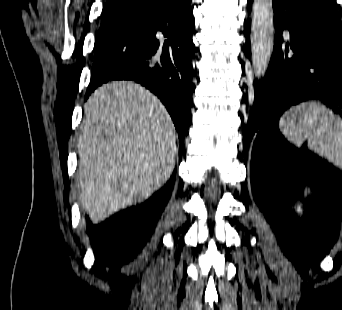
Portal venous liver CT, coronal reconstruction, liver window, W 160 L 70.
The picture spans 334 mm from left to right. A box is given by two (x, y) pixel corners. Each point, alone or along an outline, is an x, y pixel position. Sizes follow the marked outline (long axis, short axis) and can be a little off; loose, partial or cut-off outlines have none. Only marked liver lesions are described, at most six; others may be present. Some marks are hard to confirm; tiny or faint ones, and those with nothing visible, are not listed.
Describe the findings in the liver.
A hypoattenuating lesion is seen in the right hepatic lobe. Only its margin lies in this plane.
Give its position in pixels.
Location on the image: (138, 196).